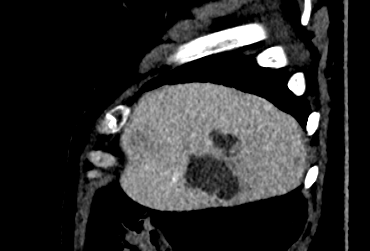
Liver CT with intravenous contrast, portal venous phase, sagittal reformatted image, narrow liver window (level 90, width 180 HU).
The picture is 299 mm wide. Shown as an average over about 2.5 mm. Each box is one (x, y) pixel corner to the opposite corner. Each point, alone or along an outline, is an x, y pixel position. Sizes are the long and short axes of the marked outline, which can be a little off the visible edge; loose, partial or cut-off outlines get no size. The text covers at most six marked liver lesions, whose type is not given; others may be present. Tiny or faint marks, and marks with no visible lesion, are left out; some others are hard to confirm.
Description: A hypoattenuating mass is seen in the right liver lobe. Its attenuation is about 35 HU; the adjacent liver is about 100 HU. It is partially enhancing, ranging from about 20 to 80 HU. It could be a cluster of lesions or two adjacent lesions that have merged. Position: (218, 174).
Summary: Hypoattenuating mass in the right liver lobe on this plane.